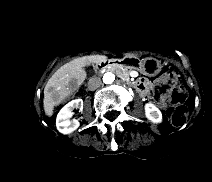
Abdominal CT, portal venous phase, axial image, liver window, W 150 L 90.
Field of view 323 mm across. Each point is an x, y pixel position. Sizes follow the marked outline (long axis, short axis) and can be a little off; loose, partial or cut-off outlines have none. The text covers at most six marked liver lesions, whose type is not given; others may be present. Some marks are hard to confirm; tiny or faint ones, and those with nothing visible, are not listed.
{"findings": "Two marked liver lesions are seen on this slice. (1) Oval hypoattenuating focal lesion, 24 x 14 mm, in the right hepatic lobe, at (54, 95). (2) 19 x 16 mm hypoattenuating lesion in the right liver lobe, at (73, 84).", "appearance": "Lesion 1's attenuation is about 95 HU; the adjacent liver is about 115 HU.", "impression": "Two liver lesions in the right lobe, the largest 2.4 cm on this slice."}